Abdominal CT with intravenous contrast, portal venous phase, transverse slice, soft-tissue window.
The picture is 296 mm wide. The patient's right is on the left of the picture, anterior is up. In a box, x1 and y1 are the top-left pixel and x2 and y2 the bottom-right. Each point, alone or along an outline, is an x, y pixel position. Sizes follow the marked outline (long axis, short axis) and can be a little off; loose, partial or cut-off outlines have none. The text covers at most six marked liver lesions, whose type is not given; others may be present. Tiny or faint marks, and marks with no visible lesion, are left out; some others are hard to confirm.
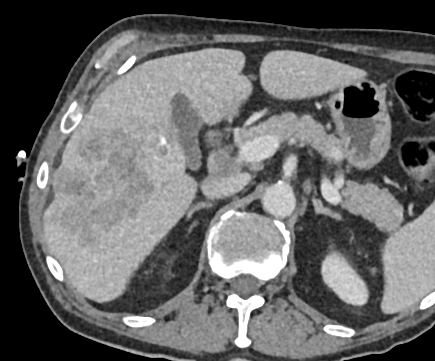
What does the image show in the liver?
There is a hypoattenuating mass lesion mainly in the right lobe, measuring about 102 x 64 mm.
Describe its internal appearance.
Its attenuation is about 85 HU; the adjacent liver is about 110 HU. It shows heterogeneous contrast enhancement, from about 55 to 115 HU.
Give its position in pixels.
It lies within x1=53 y1=121 x2=174 y2=246.